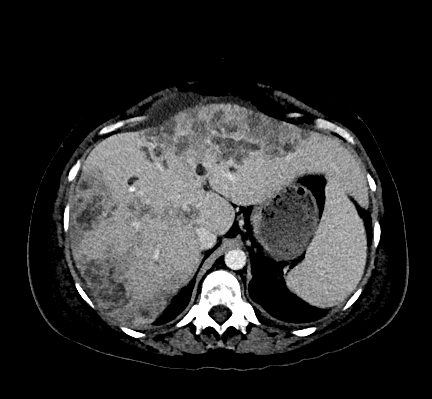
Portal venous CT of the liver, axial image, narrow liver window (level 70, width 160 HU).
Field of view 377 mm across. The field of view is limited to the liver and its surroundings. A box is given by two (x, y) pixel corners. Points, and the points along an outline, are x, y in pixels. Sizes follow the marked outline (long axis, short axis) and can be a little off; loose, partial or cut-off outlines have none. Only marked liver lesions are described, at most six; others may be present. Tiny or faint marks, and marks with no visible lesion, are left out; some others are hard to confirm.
Description: This slice shows at least nine marked areas, which belong to at least three liver lesions. (1a) Large hypoattenuating part, mostly in the left hepatic lobe, at (230, 140). (1b) Ovoid hypoattenuating part, 5.6 x 3.9 cm, in the right hepatic lobe, posteriorly, outline (106, 258) (116, 259) (125, 268) (124, 273) (125, 287) (130, 299) (130, 303) (122, 310) (106, 310) (103, 308) (101, 304) (89, 294) (80, 280) (81, 275) (80, 266) (83, 261) (91, 259) (101, 260). (1c) Lobulated hypoattenuating part, 5.0 x 3.5 cm overall, in the right lobe, outline (88, 174) (95, 175) (104, 184) (106, 188) (104, 195) (105, 203) (108, 207) (114, 206) (114, 208) (110, 209) (108, 214) (104, 215) (91, 229) (83, 230) (77, 225) (74, 219) (73, 207) (78, 198) (87, 197) (91, 194) (78, 188) (78, 183) (81, 178). (1d) Hypoattenuating part, 1.8 x 1.3 cm, in the liver, outline (188, 206) (192, 206) (197, 209) (198, 215) (193, 219) (185, 220) (178, 215) (178, 212). (1e) Oval hypoattenuating part, 2.0 x 1.2 cm, in the right liver lobe, outline (131, 203) (139, 203) (141, 205) (147, 206) (149, 208) (149, 213) (139, 217) (137, 216) (128, 207) (128, 205). (2) Hypoattenuating focal lesion in the right liver lobe, toward the back, at (163, 296). This slice passes near its lower end. Part 1a measures about 60 HU against about 85 HU in the liver around it. Its outline is notched, as when neighboring lesions touch.
IMPRESSION: Multiple liver lesions in both lobes. All are hypoattenuating to the liver.